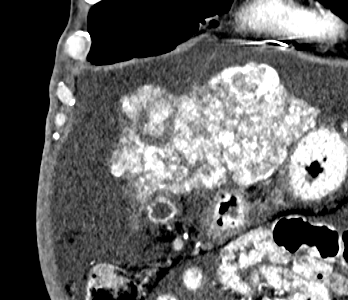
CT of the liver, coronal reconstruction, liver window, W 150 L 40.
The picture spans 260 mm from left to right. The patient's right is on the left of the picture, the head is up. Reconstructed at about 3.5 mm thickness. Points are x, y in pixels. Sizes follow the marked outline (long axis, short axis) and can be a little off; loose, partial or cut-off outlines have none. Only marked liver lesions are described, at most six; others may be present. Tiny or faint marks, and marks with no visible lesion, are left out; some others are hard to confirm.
A large hyperattenuating lesion is seen mainly in the left lobe. It measures about 80 HU against about 20 HU in the liver around it. Its attenuation is heterogeneous. Location on the image: (240, 127).